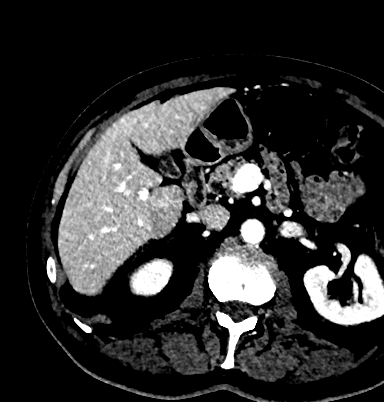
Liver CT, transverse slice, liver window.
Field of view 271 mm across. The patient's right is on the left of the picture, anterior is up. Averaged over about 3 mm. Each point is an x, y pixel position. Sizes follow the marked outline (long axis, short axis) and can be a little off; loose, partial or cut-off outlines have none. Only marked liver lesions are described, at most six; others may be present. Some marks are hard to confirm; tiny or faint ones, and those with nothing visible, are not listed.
Findings: Hypoattenuating lesion in the right lobe, about 19 x 16 mm. Its attenuation is about 105 HU; the adjacent liver is about 125 HU. It lies at (161, 219).
Conclusion: Hypoattenuating lesion, 1.9 cm, in the right lobe.